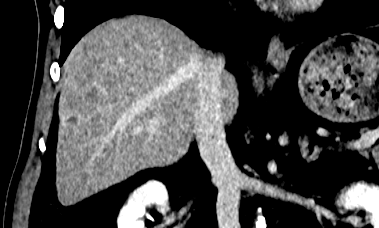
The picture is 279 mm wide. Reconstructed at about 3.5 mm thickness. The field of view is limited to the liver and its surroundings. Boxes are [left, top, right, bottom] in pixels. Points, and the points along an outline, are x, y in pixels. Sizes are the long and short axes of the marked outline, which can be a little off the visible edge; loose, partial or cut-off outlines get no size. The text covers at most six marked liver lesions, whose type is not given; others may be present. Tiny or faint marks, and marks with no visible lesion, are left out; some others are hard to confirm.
CT of the upper abdomen with intravenous contrast, portal venous phase, coronal reformatted image, liver window.
Hypoattenuating lesion in the right liver lobe, about 9 by 6 mm. It lies within [64, 117, 76, 123].